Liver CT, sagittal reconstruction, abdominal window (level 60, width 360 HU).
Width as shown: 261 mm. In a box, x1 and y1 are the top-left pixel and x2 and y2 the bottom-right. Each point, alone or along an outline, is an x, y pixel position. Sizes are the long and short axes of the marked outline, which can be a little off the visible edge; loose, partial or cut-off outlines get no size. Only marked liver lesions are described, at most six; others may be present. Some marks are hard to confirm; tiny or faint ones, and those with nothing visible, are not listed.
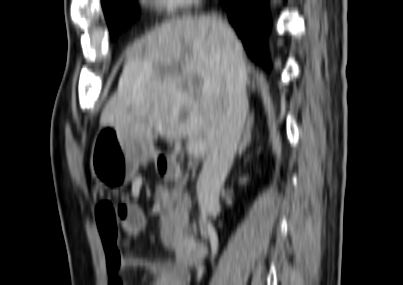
On this image: One marked liver lesion appears as two separate parts on this plane. (1a) Large heterogeneous part, in the liver, at (169, 52). (1b) Hypoattenuating part in the liver, at (218, 103). Part 1a's attenuation is heterogeneous, from about 55 to 110 HU. It may consist of adjoining lesions.